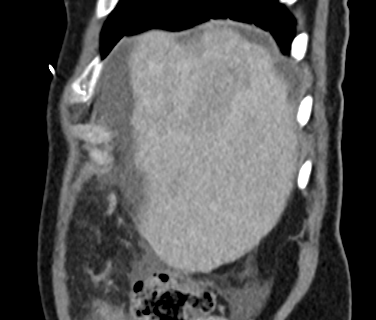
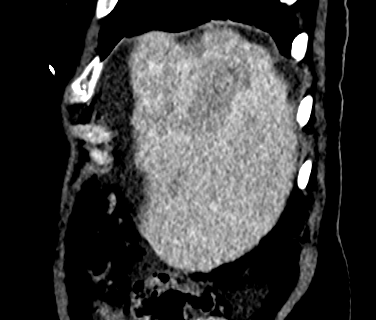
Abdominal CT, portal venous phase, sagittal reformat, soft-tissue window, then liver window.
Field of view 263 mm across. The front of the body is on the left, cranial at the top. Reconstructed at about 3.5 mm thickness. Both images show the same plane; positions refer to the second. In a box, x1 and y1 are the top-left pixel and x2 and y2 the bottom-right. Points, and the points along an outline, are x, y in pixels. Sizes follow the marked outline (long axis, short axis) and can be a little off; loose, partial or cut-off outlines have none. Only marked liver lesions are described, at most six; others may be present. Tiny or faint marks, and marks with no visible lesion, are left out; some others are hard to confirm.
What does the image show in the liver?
A large lobulated hypoattenuating lesion is seen in the right hepatic lobe.
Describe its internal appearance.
Its attenuation is about 90 HU; the adjacent liver is about 110 HU. It could be a cluster of lesions or two adjacent lesions that have merged.
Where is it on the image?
Location on the image: (224, 75).